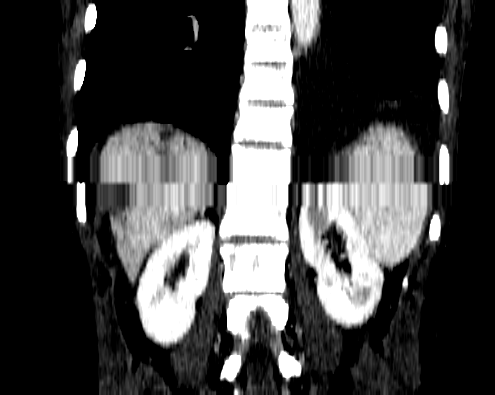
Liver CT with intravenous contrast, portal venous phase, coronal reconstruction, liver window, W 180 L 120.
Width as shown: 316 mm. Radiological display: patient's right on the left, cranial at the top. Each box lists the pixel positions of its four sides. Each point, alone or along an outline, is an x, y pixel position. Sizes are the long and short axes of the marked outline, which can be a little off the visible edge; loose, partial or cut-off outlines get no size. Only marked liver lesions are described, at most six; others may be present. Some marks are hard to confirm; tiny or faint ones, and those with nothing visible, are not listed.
At least two marked liver lesions are seen on this plane. (1) Hypoattenuating lesion in the right hepatic lobe, at (117, 200). (2) Hypoattenuating lesion in the right lobe, at (159, 133). Lesion 1 is hypoattenuating to the liver parenchyma by about 80 HU (70 versus 150 HU).